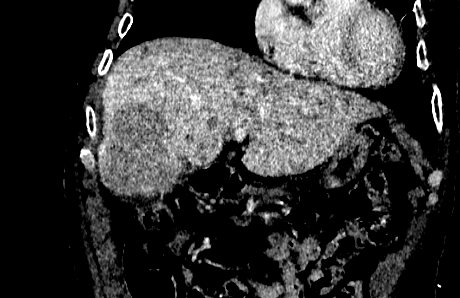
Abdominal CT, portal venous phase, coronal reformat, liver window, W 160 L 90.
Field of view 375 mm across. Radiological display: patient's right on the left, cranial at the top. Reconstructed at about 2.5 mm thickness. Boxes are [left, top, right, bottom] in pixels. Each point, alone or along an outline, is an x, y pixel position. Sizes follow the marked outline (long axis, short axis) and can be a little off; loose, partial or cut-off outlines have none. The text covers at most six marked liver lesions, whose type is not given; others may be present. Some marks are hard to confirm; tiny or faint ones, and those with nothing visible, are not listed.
Four focal liver lesions are marked on this plane. (1) Large lobulated hypoattenuating lesion mainly in the right lobe, at (135, 163). (2) Lobulated mass with heterogeneous enhancement, in the left liver lobe, at (254, 85). (3) Hypoattenuating focal lesion, 9 mm, in the liver, outline 211,118 215,118 217,120 217,124 214,127 209,127 208,125 208,122. (4) 9 x 7 mm hypoattenuating lesion in the right lobe, outline 145,45 150,49 150,53 147,55 144,55 142,53 142,48. Lesion 1 measures about 85 HU against about 115 HU in the liver around it. It may consist of adjoining lesions.